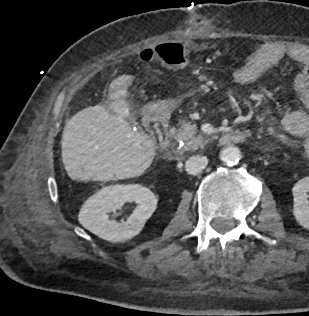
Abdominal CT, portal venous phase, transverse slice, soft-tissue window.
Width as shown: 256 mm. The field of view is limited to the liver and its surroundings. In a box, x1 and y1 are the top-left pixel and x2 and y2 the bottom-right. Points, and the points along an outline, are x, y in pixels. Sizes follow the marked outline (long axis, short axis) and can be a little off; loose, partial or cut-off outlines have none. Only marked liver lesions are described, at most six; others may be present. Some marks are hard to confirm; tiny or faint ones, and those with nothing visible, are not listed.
No marked lesion here.